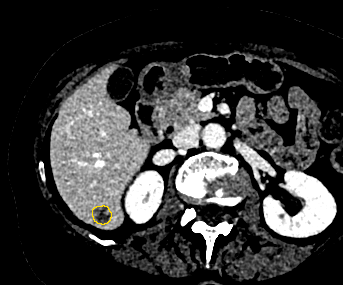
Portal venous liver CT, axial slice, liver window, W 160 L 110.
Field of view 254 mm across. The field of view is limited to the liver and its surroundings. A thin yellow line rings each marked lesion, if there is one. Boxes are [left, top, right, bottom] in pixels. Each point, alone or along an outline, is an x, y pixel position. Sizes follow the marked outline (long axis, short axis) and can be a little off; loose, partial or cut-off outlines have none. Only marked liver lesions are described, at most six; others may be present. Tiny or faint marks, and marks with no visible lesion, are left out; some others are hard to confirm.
Findings: There is a hypoattenuating lesion in the right lobe, posteriorly, measuring about 14 x 13 mm. Its attenuation is about 65 HU; the adjacent liver is about 125 HU.
Impression: Hypoattenuating lesion in the right lobe, up to 1.4 cm here.